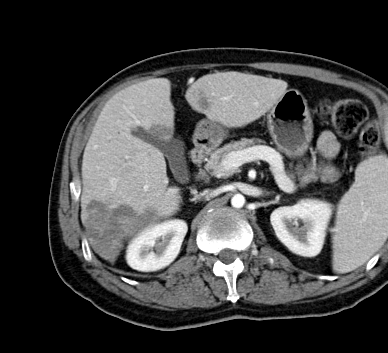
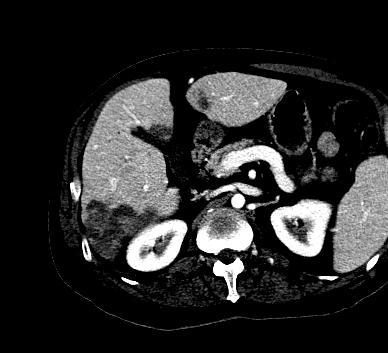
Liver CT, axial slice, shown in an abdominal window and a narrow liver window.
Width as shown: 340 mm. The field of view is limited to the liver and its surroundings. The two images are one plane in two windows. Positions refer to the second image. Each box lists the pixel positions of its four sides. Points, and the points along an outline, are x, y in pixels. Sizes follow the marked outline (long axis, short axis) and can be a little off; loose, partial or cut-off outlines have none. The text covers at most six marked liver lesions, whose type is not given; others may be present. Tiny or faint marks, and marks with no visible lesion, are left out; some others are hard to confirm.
This slice shows three marked areas, which belong to two liver lesions. (1a) Large lobulated hypoattenuating part in the right liver lobe, at (106, 226). This slice passes near its lower end. (1b) Oval hypoattenuating part, in the left liver lobe, at (203, 102). This slice passes near its lower end. (2) Hypoattenuating focal lesion, in the liver, at (158, 129). Part 1a measures about 60 HU against about 125 HU in the liver around it. It may consist of adjoining lesions.